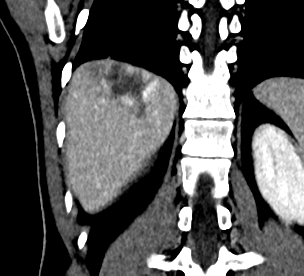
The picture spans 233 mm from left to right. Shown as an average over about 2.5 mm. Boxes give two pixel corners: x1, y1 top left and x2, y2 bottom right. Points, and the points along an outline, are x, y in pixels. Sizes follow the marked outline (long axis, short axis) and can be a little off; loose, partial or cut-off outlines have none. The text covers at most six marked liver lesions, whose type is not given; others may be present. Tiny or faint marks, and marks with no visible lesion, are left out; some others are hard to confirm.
Portal venous CT of the liver, coronal reconstruction, liver window, W 200 L 100.
This plane shows two marked areas that join into one lesion outside it. (1a) Lobulated hypoattenuating part, in the right lobe, at (120, 82). (1b) Hypoattenuating part in the right hepatic lobe, at (141, 109). Part 1a is hypoattenuating to the liver parenchyma by about 55 HU (60 versus 115 HU). It shows heterogeneous contrast enhancement, from about 40 to 90 HU. Its outline is notched, as when neighboring lesions touch.